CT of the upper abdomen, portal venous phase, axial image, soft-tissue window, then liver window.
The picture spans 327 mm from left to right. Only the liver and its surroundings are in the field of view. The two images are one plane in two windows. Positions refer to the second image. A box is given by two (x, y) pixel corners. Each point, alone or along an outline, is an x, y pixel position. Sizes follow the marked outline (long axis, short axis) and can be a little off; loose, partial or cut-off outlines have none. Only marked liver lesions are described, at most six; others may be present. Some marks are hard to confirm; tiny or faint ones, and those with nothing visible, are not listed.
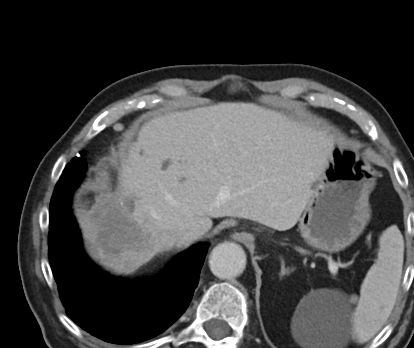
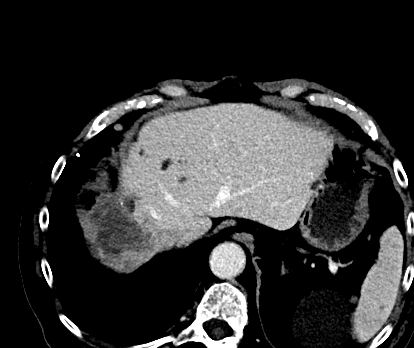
Findings: This slice shows five marked liver lesions. (1) Hypoattenuating, poorly enhancing mass, 52 x 46 mm, in the liver, within (89, 197)-(147, 255). (2) 10 x 6 mm oval hypoattenuating focal lesion in the liver, within (162, 159)-(170, 169). (3) Hypoattenuating lesion in the liver, at (314, 185). (4) 6 mm hypoattenuating focal lesion in the liver, within (179, 177)-(185, 182). (5) Hypoattenuating focal lesion, 4 mm, in the liver, within (139, 150)-(143, 155). Lesions 4 and 5 are too small to characterize. Lesion 1 measures about 45 HU against about 85 HU in the liver around it.
Impression: Five liver lesions, the largest 5.2 cm on this slice. All are hypoattenuating to the liver.